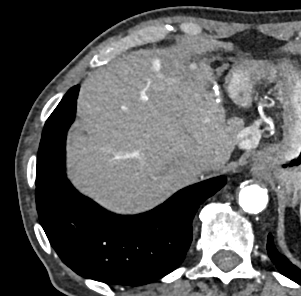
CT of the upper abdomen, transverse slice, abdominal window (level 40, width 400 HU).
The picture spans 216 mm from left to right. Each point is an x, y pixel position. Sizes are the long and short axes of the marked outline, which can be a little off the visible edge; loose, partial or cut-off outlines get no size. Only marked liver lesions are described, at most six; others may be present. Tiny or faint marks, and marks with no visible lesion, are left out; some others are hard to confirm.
This slice shows two marked liver lesions. (1) 8 mm hyperattenuating lesion in the liver, at (157, 64). (2) Hyperattenuating focal lesion, 8 mm, in the left liver lobe, at (192, 67). Lesion 2 is too small to characterize.